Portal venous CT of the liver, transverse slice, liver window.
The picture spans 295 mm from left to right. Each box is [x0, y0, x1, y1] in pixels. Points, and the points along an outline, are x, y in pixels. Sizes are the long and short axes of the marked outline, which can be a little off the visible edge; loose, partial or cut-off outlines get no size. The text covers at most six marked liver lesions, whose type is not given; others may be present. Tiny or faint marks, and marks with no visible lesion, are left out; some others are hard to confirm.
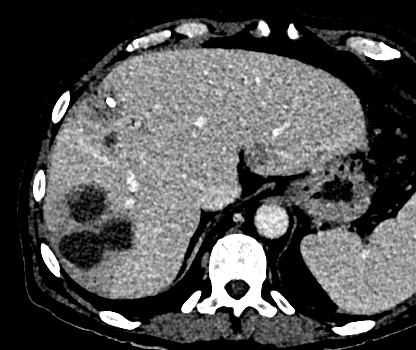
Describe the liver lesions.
Five focal liver lesions are marked on this slice. (1) Hypoattenuating mass in the right hepatic lobe, 61 by 53 mm overall, within [57, 185, 134, 270]. (2) Hypoattenuating lesion in the right hepatic lobe, anteriorly, at (97, 110). (3) Hypoattenuating lesion, 17 by 14 mm, in the liver, within [246, 145, 267, 166]. (4) Hypoattenuating, poorly enhancing lesion, 11 by 10 mm, in the right liver lobe, within [103, 132, 116, 146]. (5) Hypoattenuating focal lesion in the left liver lobe, at (321, 153). It is larger on the slices above.
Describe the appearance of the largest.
Lesion 1's attenuation is about 30 HU; the adjacent liver is about 100 HU. It is partially enhancing, ranging from about 10 to 75 HU. It could be a cluster of lesions or two adjacent lesions that have merged.